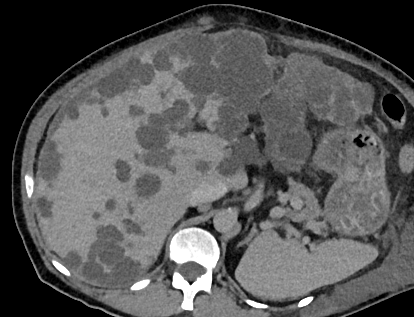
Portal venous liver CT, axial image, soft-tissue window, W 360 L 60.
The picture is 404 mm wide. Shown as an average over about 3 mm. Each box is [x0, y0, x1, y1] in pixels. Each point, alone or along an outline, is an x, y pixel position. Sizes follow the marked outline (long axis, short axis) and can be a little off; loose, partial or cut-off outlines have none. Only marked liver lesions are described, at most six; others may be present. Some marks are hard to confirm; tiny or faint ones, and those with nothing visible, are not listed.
There are 14 marked areas on this slice; they are parts of three liver lesions. (1a) Large hypoattenuating part, mainly in the left lobe, at (254, 119). (1b) Hypoattenuating part in the right hepatic lobe, 76 x 56 mm overall, outline 108,225 116,227 122,233 124,242 131,245 125,249 125,254 140,265 141,272 138,276 118,281 108,272 102,281 91,280 84,274 76,273 65,259 70,252 75,252 85,261 88,258 90,246 96,239 97,228. (1c) Hypoattenuating part, 73 x 46 mm overall, mainly in the left lobe, outline 178,100 188,104 187,116 193,124 193,132 185,133 179,126 168,131 169,138 164,146 173,151 176,166 171,171 165,171 142,160 144,146 136,133 139,127 147,124 149,116 163,114. (1d) 38 x 18 mm hypoattenuating part in the right liver lobe, subcapsular, outline 46,141 53,141 56,144 59,151 58,167 56,170 56,174 51,179 46,179 41,175 41,162 43,157 42,156 42,145. (1e) 28 x 24 mm hypoattenuating part in the liver, outline 146,173 150,173 157,176 160,180 160,187 155,194 149,197 140,197 136,194 134,186 136,180 141,175. (2) 24 x 16 mm ovoid hypoattenuating lesion mainly in the right lobe, outline 118,159 125,161 130,167 131,176 127,181 120,181 116,176 116,169 114,164 116,160. Part 1a measures about 15 HU against about 70 HU in the liver around it. Its outline is notched, as when neighboring lesions touch.